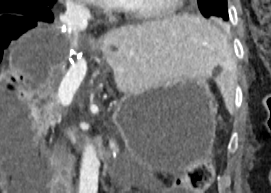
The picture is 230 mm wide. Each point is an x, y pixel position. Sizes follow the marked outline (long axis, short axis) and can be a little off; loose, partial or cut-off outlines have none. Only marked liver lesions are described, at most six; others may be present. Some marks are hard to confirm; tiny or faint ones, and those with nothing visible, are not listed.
CT abdomen, coronal reformat, soft-tissue window, W 400 L 50.
- Findings: This plane shows two marked liver lesions. (1) 9 mm hypoattenuating focal lesion in the liver, at (217, 70). (2) 7 x 5 mm hypoattenuating lesion in the liver, at (113, 48). At this size, lesion 2 is too small to characterize.
- Impression: Multiple liver lesions, up to 9 mm here.